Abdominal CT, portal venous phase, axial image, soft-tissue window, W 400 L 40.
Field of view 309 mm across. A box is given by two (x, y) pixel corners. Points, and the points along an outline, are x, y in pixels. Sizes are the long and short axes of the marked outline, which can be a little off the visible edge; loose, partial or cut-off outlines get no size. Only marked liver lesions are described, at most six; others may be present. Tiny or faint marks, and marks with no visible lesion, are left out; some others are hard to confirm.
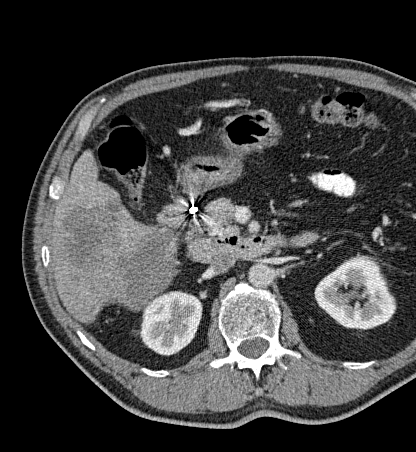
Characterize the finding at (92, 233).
Hypoattenuating, poorly enhancing lesion in the right liver lobe, about 5.9 x 4.7 cm. It is hypoattenuating to the liver parenchyma by about 35 HU (45 versus 80 HU).
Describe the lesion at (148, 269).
Poorly enhancing, hypoattenuating mass lesion in the right lobe, abutting the liver capsule, about 6.0 x 4.2 cm. Its attenuation is about 40 HU; the adjacent liver is about 75 HU.